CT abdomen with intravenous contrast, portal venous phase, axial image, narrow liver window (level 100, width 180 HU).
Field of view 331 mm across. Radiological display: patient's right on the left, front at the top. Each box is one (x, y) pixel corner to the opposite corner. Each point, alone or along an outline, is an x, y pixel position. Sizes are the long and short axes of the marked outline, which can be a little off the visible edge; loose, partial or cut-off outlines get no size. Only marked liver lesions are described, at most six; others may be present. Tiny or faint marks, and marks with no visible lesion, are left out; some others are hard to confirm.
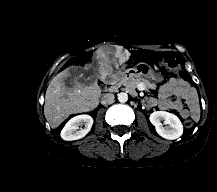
Findings: Large hypoattenuating lesion in the liver. Its attenuation is about 70 HU; the adjacent liver is about 100 HU. Its outline is notched, as when neighboring lesions touch. It lies at (87, 75).
Impression: Large hypoattenuating lesion in the liver on this slice.